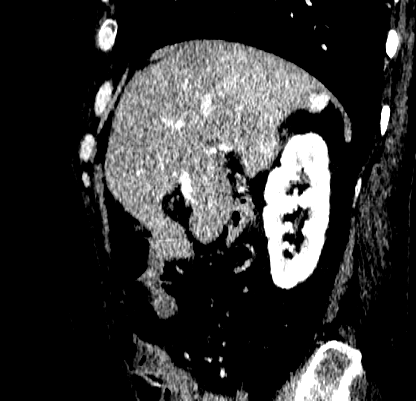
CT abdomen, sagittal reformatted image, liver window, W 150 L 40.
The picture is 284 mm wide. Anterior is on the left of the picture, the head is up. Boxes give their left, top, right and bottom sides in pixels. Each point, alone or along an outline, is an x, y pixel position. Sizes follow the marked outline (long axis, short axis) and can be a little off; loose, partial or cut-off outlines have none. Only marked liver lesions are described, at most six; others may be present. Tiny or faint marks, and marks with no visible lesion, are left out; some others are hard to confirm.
Two focal liver lesions are marked on this plane. (1) Hyperattenuating lesion in the right liver lobe, toward the back, at (266, 147). (2) Hyperattenuating lesion in the right hepatic lobe, posteriorly, subcapsular, at (318, 102). Lesion 1 measures about 85 HU against about 60 HU in the liver around it.